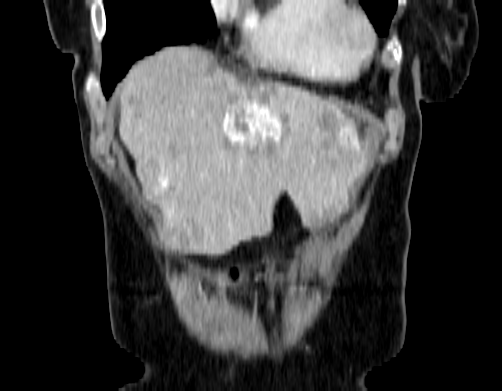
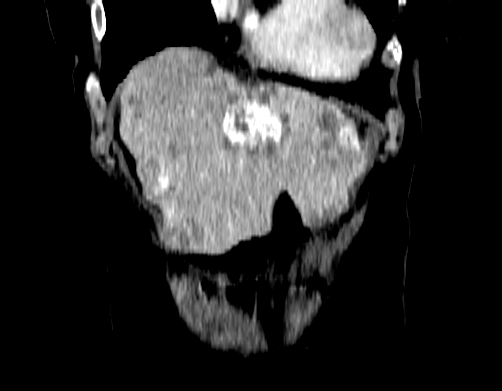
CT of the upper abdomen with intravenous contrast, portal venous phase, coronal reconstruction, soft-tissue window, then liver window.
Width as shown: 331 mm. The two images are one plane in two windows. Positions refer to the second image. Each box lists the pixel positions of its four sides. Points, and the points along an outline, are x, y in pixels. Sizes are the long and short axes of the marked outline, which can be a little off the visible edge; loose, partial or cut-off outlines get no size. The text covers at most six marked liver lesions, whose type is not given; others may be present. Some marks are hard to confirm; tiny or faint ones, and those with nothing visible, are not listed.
- Findings: This plane shows at least five marked areas, which belong to at least four liver lesions. (1) Large mass lesion with heterogeneous enhancement in the left hepatic lobe, at (253, 125). (2) Lobulated heterogeneously enhancing lesion, in the left liver lobe, at (342, 147). (3a) Slightly hypoattenuating part in the liver, at (182, 232). Only its margin lies in this plane. (3b) Faintly hyperattenuating part, in the liver, at (158, 183). This plane passes near its edge. (4) Hypoattenuating lesion in the liver, at (168, 147). This plane passes near its edge.
- Appearance: Lesion 1 ranges from about 90 to 230 HU. It could be a cluster of lesions or two adjacent lesions that have merged.
- Impression: Multiple liver lesions.